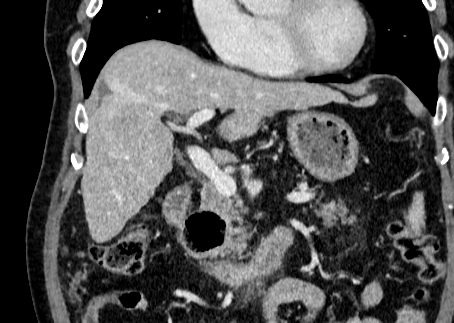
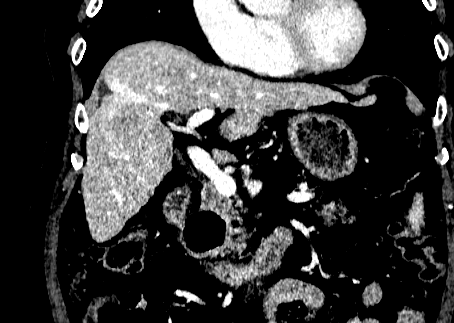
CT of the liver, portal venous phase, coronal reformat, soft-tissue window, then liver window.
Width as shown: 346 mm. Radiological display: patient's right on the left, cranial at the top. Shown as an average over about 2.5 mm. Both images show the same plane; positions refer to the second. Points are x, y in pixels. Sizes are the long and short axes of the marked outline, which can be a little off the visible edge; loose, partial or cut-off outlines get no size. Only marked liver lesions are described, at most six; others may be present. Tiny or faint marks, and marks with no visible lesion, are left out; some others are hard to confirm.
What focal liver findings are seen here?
Rounded mildly hypoattenuating lesion in the right hepatic lobe, about 29 by 25 mm.
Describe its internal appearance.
It measures about 100 HU against about 115 HU in the liver around it.
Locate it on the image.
Location on the image: (129, 122).